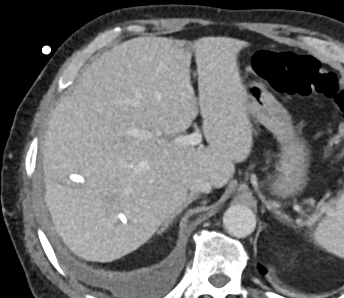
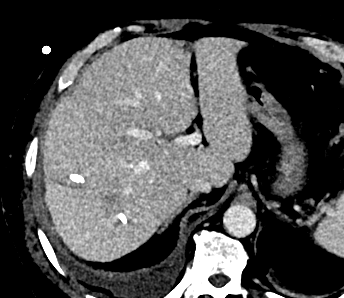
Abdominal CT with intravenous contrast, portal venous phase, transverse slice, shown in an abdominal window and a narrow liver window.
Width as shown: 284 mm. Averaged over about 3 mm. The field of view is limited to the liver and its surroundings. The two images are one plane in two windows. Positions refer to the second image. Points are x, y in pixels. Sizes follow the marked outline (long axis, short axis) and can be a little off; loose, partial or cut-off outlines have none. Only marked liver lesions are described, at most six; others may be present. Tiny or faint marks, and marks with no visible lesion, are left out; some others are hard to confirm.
- Findings: At least two marked liver lesions are seen on this slice. (1) Faintly hypoattenuating lesion, in the right lobe, at (111, 196). This slice passes near its lower end. (2) Hypoattenuating lesion, 0.9 cm, in the left liver lobe, subcapsular, at (186, 47).
- Appearance: Lesion 1 is hypoattenuating to the liver parenchyma by about 15 HU (85 versus 100 HU).
- Impression: Multiple liver lesions in both lobes.